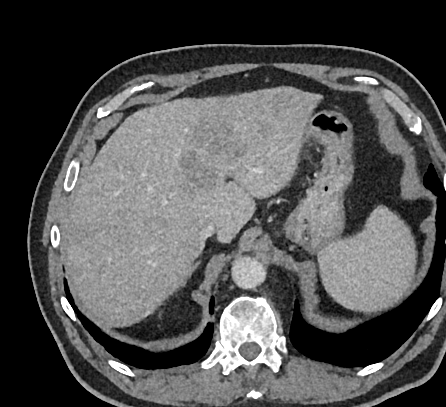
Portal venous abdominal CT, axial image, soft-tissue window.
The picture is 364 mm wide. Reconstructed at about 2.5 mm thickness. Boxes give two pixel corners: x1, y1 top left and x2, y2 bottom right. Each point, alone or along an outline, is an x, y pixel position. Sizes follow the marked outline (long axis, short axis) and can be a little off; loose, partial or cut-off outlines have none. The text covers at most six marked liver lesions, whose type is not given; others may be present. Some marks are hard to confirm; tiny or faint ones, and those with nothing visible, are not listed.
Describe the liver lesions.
There is a hypoattenuating lesion mainly in the left lobe, measuring about 65 by 49 mm.
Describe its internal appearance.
It measures about 65 HU against about 85 HU in the liver around it.
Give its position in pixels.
Location on the image: x1=179 y1=115 x2=248 y2=190.